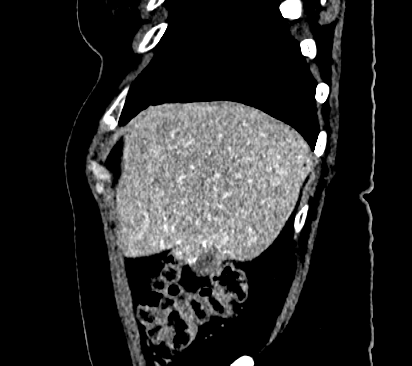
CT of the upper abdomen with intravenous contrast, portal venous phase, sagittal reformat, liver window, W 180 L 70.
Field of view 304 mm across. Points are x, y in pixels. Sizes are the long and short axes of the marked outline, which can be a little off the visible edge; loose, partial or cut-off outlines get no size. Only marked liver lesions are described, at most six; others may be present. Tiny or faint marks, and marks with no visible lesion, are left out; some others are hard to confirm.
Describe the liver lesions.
A hypoattenuating, poorly enhancing lesion is seen in the right hepatic lobe, abutting the liver capsule; it measures about 21 x 16 mm on this plane.
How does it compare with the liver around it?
Its attenuation is about 45 HU; the adjacent liver is about 95 HU.